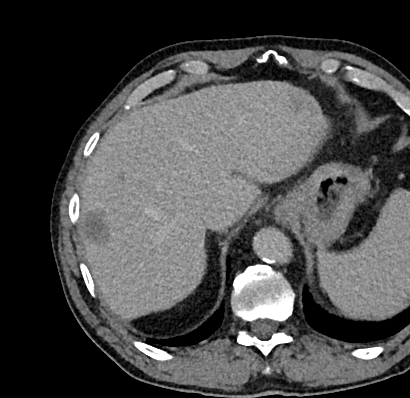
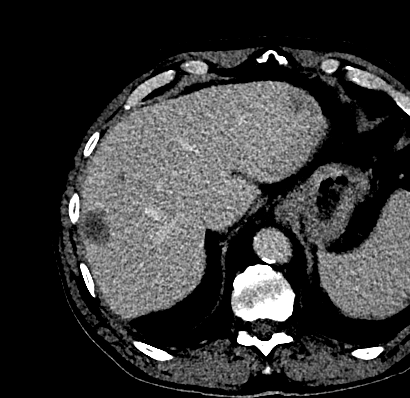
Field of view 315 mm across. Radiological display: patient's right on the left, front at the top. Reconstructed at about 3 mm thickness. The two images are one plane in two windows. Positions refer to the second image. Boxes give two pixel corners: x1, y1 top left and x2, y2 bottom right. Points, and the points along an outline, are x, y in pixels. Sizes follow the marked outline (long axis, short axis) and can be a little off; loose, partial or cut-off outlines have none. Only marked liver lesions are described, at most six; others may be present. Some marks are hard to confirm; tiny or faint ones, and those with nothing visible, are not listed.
Liver CT, axial image, soft-tissue window, then liver window.
{"findings": "This slice shows three marked liver lesions. (1) 2.8 x 2.3 cm hypoattenuating lesion in the right liver lobe, within x1=81 y1=209 x2=110 y2=244. (2) Hypoattenuating lesion, in the left liver lobe, at (295, 105). (3) Hypoattenuating focal lesion, 0.5 cm, in the right liver lobe, within x1=119 y1=175 x2=124 y2=180. At this size, lesion 3 is too small to characterize.", "appearance": "Lesion 1 is hypoattenuating to the liver parenchyma by about 40 HU (45 versus 85 HU).", "impression": "Three liver lesions in both lobes, the largest 2.8 cm on this slice. All are hypoattenuating to the liver."}